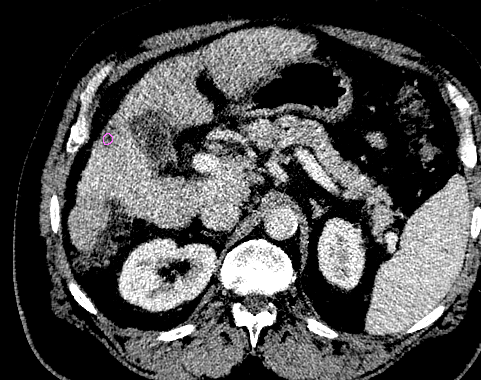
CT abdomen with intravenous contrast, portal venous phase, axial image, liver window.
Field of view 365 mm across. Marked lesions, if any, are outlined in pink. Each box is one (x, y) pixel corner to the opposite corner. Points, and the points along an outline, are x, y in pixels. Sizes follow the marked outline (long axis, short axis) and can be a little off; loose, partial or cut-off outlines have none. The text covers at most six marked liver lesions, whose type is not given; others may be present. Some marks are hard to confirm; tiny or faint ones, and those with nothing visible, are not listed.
Hypoattenuating lesion in the right hepatic lobe, about 8 by 6 mm. It is too small to characterize.